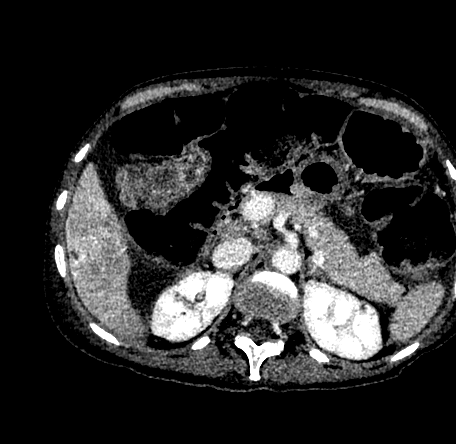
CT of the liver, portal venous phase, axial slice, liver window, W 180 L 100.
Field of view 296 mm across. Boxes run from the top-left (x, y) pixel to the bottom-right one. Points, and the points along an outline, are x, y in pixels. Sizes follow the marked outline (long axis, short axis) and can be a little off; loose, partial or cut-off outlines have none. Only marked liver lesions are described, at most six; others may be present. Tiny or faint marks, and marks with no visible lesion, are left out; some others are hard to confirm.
Findings: Hypoattenuating lesion in the right liver lobe, about 5 mm. At this size it is too small to characterize. Location on the image: (72, 251) to (77, 258).
Summary: Hypoattenuating lesion in the right liver lobe, 5 mm on this slice.